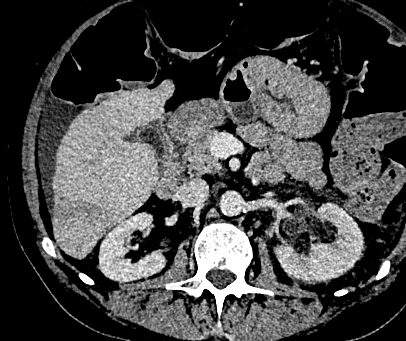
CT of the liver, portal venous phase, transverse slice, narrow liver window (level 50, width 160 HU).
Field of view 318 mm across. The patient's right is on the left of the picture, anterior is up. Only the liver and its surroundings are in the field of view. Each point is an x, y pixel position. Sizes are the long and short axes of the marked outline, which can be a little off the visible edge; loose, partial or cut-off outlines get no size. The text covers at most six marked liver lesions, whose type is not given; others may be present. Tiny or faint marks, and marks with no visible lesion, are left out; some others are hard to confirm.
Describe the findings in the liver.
A slightly hypoattenuating mass lesion is seen in the right liver lobe.
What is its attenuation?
It measures about 55 HU against about 70 HU in the liver around it.
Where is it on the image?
It lies at (77, 211).